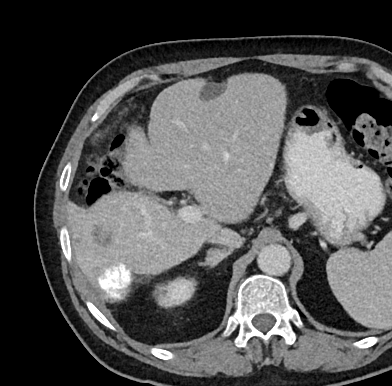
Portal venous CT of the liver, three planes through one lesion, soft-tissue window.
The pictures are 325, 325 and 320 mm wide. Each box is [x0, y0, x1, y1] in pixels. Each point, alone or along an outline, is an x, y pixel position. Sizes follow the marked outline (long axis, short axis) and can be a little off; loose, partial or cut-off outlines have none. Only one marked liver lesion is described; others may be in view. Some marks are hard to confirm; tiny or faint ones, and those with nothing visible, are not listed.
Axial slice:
This slice shows a hypoattenuating focal lesion in the left liver lobe, subcapsular, about 22 by 15 mm. Its attenuation is about 15 HU; the adjacent liver is about 95 HU. It is well defined. It lies within [200, 81, 224, 100].
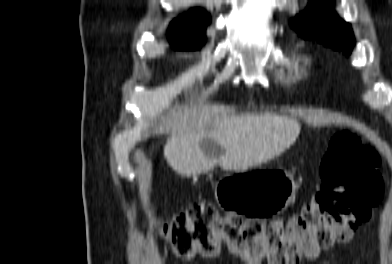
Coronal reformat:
23 by 16 mm. Position: [200, 138, 224, 158].
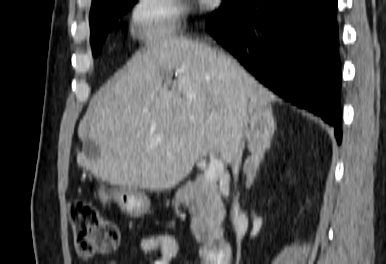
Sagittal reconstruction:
21 by 15 mm. Location on the image: [81, 138, 100, 158].
IMPRESSION: The lesion has a longest axial diameter of 22 mm over all slices, spans 18 mm from top to bottom and holds about 3 mL.